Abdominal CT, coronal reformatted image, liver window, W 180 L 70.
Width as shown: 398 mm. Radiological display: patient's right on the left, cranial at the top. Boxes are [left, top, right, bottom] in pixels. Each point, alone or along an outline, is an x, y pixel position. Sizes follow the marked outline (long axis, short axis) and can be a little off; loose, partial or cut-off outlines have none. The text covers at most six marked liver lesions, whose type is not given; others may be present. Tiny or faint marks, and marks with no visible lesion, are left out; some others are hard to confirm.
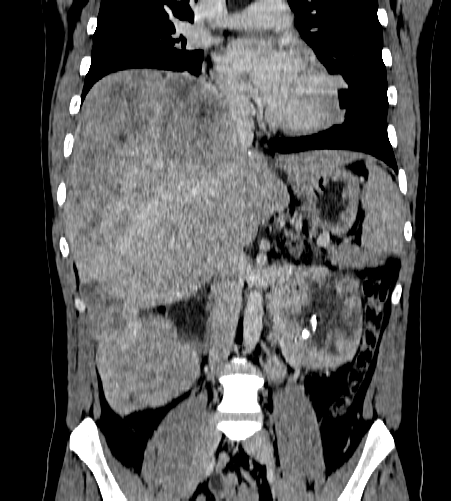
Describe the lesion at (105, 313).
Hypoattenuating mass lesion in the right hepatic lobe, about 55 x 42 mm. It is hypoattenuating to the liver parenchyma by about 25 HU (60 versus 85 HU).
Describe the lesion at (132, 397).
Hypoattenuating focal lesion in the right liver lobe, about 8 mm.
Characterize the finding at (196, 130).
Large slightly hypoattenuating mass lesion mostly in the right hepatic lobe, subcapsular. It measures about 70 HU against about 80 HU in the liver around it. It could be a cluster of lesions or two adjacent lesions that have merged.